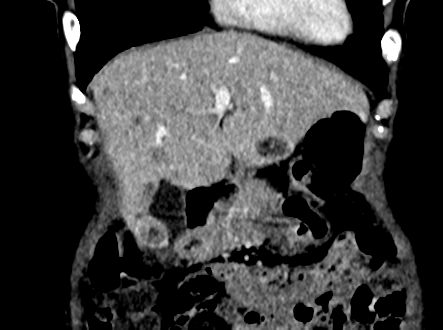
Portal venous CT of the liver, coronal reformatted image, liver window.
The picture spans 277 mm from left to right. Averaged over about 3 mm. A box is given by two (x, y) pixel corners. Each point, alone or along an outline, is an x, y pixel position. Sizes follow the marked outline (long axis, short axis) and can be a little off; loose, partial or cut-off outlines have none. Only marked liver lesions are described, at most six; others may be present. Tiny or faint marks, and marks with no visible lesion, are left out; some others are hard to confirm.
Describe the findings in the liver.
At least four marked liver lesions are seen on this plane. (1) 20 x 14 mm ovoid poorly enhancing, hypoattenuating lesion in the left hepatic lobe, within (257, 136)-(288, 157). (2) Hypoattenuating lesion in the liver, at (153, 233). (3) Hypoattenuating lesion in the liver, at (136, 215). (4) 4 mm hypoattenuating lesion in the liver, within (147, 184)-(152, 189). At this size, lesion 4 is too small to characterize.
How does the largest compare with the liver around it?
Lesion 1's attenuation is about 55 HU; the adjacent liver is about 100 HU.